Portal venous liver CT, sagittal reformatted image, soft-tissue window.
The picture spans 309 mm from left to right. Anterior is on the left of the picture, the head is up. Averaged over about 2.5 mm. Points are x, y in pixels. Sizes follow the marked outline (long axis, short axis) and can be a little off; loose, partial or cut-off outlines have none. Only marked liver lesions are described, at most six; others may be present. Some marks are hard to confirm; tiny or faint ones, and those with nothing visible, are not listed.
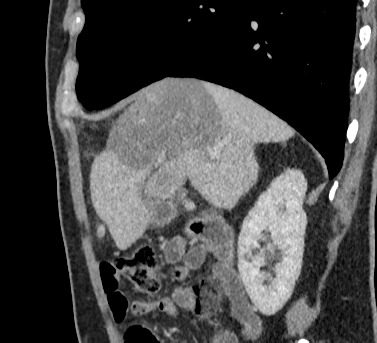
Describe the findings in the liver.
This plane shows two marked areas that join into one lesion outside it. (1a) 95 by 61 mm poorly enhancing, hypoattenuating part mainly in the right lobe, subcapsular, at (179, 116). (1b) Hypoattenuating part, in the right hepatic lobe, at (155, 188).
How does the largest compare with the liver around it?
Part 1a's attenuation is about 55 HU; the adjacent liver is about 100 HU.